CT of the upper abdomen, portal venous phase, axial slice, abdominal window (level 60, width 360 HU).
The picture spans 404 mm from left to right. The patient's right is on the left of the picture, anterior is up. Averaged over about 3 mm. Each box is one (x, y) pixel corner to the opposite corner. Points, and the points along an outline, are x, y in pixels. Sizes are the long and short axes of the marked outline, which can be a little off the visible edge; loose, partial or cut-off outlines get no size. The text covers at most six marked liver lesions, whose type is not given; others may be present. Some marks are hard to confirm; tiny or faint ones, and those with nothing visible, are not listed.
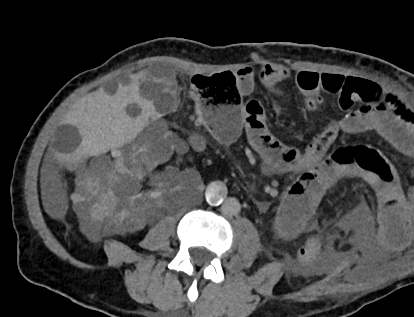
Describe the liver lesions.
This slice shows five marked areas, which belong to three liver lesions. (1a) Hypoattenuating part mostly in the left hepatic lobe, at (163, 97). It is larger on the slices above. (2) Rounded hypoattenuating focal lesion, 3.1 x 2.9 cm, in the right liver lobe, within (51, 124) to (81, 153). (1b) Hypoattenuating part, in the liver, at (111, 85). This slice passes near its lower end. (3) 1.7 x 1.5 cm round hypoattenuating lesion in the liver, within (125, 103) to (141, 117). (1c) Hypoattenuating part, in the left liver lobe, at (159, 71). It is larger on the slices above.
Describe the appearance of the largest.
Part 1a measures about 10 HU against about 75 HU in the liver around it.